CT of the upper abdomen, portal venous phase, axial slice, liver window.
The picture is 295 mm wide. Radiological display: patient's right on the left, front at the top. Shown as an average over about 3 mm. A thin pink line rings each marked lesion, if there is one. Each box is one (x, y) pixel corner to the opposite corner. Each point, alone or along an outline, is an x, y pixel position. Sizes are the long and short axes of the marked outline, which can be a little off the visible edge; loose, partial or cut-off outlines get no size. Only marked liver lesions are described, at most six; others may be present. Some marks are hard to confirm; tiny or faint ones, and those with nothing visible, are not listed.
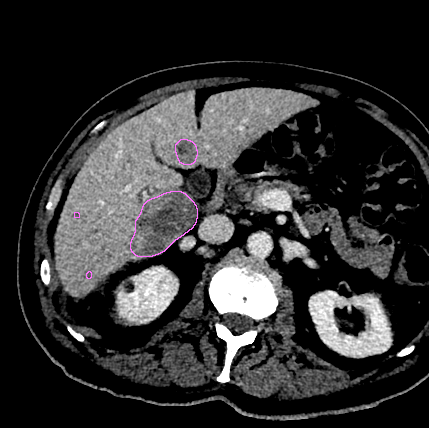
Four marked liver lesions are seen on this slice. (1) 53 x 32 mm ovoid hypoattenuating, poorly enhancing lesion mostly in the right hepatic lobe, subcapsular, at (163, 219). (2) Hypoattenuating focal lesion, 17 x 14 mm, in the liver, at (186, 150). (3) 4 mm hypoattenuating lesion in the right lobe, posteriorly, at (89, 274). (4) Hypoattenuating focal lesion, 3 mm, in the right liver lobe, at (76, 214). At this size, lesions 3 and 4 are too small to characterize. Lesion 1 measures about 55 HU against about 95 HU in the liver around it.